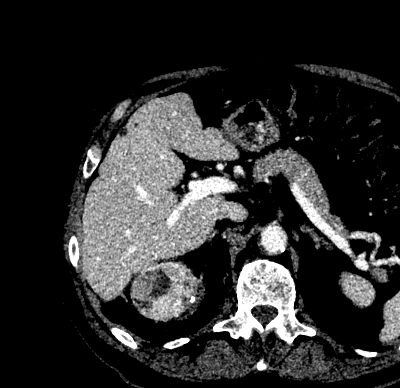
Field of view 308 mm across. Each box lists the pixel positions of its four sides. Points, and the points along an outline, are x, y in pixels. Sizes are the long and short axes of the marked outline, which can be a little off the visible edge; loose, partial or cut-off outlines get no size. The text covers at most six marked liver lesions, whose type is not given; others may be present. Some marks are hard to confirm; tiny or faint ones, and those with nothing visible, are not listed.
Liver CT with intravenous contrast, portal venous phase, transverse slice, narrow liver window (level 100, width 200 HU).
{"findings": "There is a hypoattenuating lesion in the right lobe, toward the front, measuring about 6 mm. At this size it is too small to characterize.", "position": "left=121, top=129, right=126, bottom=135.", "impression": "Hypoattenuating lesion, 6 mm, in the right lobe."}